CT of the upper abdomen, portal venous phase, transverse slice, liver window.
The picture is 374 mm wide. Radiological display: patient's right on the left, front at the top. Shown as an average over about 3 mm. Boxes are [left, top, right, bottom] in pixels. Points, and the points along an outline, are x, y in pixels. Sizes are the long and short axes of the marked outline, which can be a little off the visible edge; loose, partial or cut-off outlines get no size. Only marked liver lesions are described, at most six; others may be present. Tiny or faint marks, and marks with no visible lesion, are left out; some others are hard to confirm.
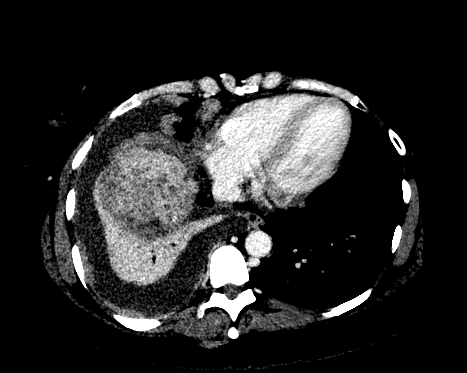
FINDINGS: There is a large almost isoattenuating mass mainly in the right lobe. This slice passes near its upper end. It measures about 90 HU against about 95 HU in the liver around it. Position: (134, 189).
IMPRESSION: Large almost isoattenuating mass mainly in the right lobe on this slice.